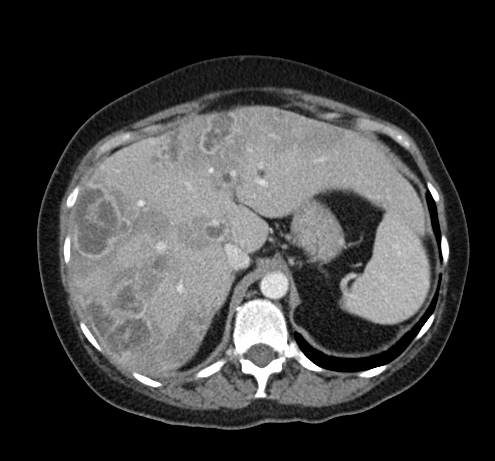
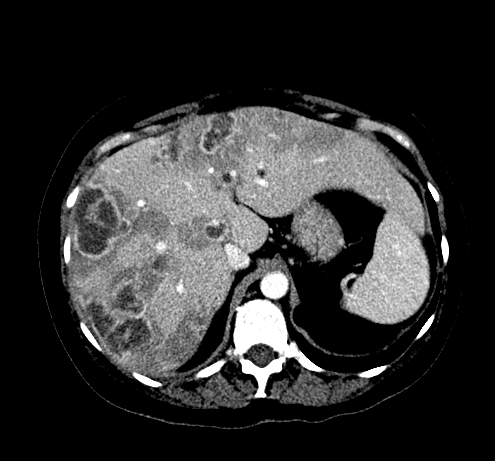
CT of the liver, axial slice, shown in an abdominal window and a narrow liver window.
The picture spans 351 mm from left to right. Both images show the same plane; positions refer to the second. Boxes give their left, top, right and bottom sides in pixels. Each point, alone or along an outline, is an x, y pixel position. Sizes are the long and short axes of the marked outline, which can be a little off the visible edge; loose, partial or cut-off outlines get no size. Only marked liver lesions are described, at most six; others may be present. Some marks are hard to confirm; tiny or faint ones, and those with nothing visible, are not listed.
There are at least nine marked areas on this slice; they are parts of at least five liver lesions. (1a) Hypoattenuating part in the right liver lobe, 79 x 51 mm overall, outline (156, 255) (164, 255) (167, 265) (159, 273) (159, 281) (155, 289) (142, 298) (141, 309) (136, 315) (146, 323) (152, 337) (141, 348) (115, 355) (108, 349) (94, 327) (87, 308) (91, 303) (98, 303) (108, 309) (119, 273) (143, 266). (1b) Hypoattenuating part in the right lobe, 71 x 47 mm overall, outline (87, 189) (99, 189) (106, 194) (118, 192) (128, 208) (134, 212) (148, 209) (161, 212) (168, 220) (168, 230) (159, 238) (145, 232) (118, 234) (109, 241) (102, 252) (97, 254) (81, 250) (70, 215) (77, 196). (1c) Hypoattenuating part, 33 x 23 mm, in the right liver lobe, outline (203, 216) (212, 223) (221, 224) (223, 226) (223, 231) (221, 235) (213, 239) (207, 246) (201, 249) (194, 249) (187, 246) (180, 239) (179, 229) (189, 224) (194, 218). (2) Hypoattenuating mass lesion mainly in the right lobe, at (194, 322). (3a) Ovoid hypoattenuating part in the left liver lobe, at (221, 126). It is larger on the slices below. (3b) Mildly hypoattenuating part in the left lobe, at (282, 129). This slice passes near its upper end. Part 1a's attenuation is about 50 HU; the adjacent liver is about 95 HU. It is heterogeneous, ranging from about 20 to 95 HU. It could be a cluster of lesions or two adjacent lesions that have merged.